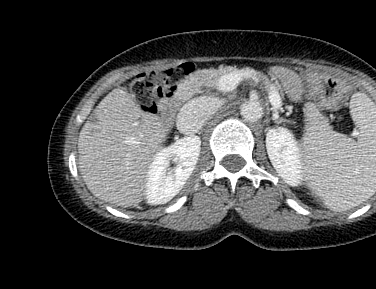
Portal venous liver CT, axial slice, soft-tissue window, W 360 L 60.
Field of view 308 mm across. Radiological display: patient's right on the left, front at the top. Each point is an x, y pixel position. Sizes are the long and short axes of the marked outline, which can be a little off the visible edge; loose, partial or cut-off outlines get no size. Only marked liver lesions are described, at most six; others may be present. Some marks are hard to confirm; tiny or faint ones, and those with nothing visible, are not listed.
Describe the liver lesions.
Hypoattenuating lesion in the right lobe.
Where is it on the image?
It lies at (94, 118).